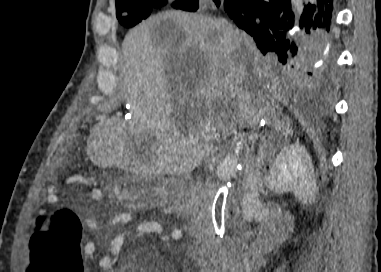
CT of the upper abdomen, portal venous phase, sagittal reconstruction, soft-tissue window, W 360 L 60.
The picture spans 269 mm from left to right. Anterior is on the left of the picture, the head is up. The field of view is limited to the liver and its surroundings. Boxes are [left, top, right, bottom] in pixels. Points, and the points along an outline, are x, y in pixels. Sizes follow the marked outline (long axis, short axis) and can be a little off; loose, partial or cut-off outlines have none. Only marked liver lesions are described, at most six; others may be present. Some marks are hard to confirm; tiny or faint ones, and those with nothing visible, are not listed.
This plane shows two marked liver lesions. (1) Large poorly enhancing, hypoattenuating mass lesion in the liver, at (190, 69). (2) 2.8 x 2.5 cm rounded poorly enhancing, hypoattenuating lesion in the liver, outline 138,130 149,130 154,134 157,141 157,156 154,162 151,164 131,163 125,153 124,141 126,137 129,133 137,132. Lesion 1 is hypoattenuating to the liver parenchyma by about 35 HU (40 versus 75 HU). It could be a cluster of lesions or two adjacent lesions that have merged.